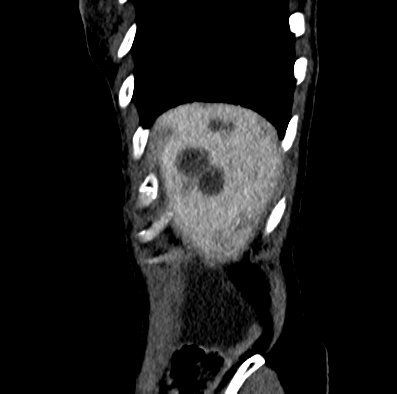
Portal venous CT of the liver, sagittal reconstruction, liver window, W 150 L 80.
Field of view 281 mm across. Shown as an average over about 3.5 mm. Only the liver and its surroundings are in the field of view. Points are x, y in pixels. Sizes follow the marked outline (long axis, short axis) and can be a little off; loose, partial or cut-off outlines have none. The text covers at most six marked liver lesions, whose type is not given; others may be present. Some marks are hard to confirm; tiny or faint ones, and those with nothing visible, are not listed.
This plane shows at least three marked areas, which belong to at least two liver lesions. (1a) Poorly enhancing, hypoattenuating part, 4.1 x 3.2 cm, in the right lobe, at (194, 165). (1b) 1.8 x 1.1 cm poorly enhancing, hypoattenuating part in the right lobe, at (216, 125). (2) Hypoattenuating lesion, in the right lobe, at (165, 132). This plane passes near its edge. Part 1a measures about 45 HU against about 95 HU in the liver around it.